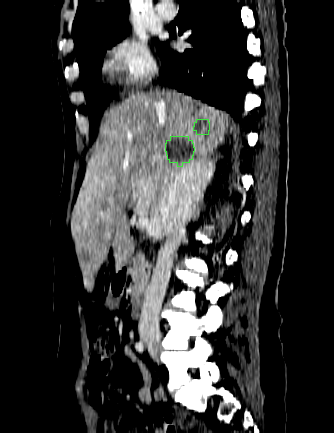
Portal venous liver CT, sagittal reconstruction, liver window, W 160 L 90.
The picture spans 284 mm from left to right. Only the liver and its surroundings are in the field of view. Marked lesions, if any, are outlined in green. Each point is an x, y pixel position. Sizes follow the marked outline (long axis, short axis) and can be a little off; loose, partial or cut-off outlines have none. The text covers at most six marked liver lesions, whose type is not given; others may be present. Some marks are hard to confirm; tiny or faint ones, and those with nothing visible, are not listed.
Description: Two focal liver lesions are marked on this plane. (1) 26 by 23 mm rounded poorly enhancing, hypoattenuating lesion in the liver, at (179, 149). (2) 14 by 13 mm round hypoattenuating lesion in the liver, at (202, 126). Lesion 1 measures about 50 HU against about 105 HU in the liver around it.
IMPRESSION: Two liver lesions, the largest 2.6 cm on this plane.